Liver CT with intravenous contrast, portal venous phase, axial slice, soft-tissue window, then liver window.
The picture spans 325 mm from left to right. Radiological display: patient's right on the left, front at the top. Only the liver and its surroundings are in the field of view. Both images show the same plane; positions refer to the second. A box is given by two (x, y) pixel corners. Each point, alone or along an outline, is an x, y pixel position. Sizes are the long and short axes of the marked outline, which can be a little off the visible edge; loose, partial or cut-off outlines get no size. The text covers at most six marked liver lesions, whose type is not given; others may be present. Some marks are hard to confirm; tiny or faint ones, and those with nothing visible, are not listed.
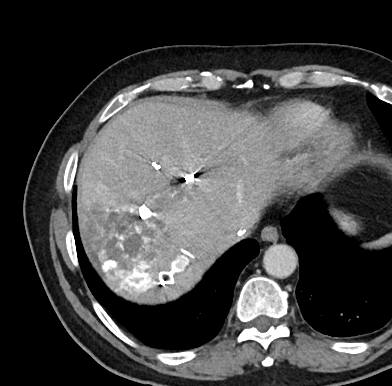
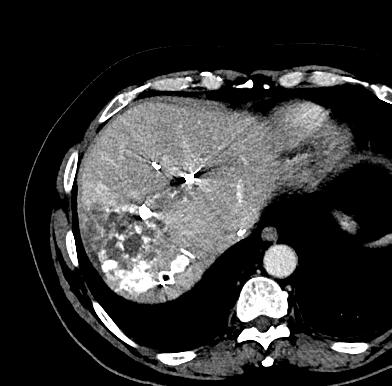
On this image: This slice shows two marked liver lesions. (1) Large heterogeneous lesion, in the right lobe, at (140, 265). (2) Hypoattenuating lesion, in the liver, at (176, 187). Lesion 1's attenuation is heterogeneous, from about 35 to 245 HU. A markedly hyperattenuating focus of over 1000 HU lies within it at (162, 282).
Summary: Two liver lesions on this slice.